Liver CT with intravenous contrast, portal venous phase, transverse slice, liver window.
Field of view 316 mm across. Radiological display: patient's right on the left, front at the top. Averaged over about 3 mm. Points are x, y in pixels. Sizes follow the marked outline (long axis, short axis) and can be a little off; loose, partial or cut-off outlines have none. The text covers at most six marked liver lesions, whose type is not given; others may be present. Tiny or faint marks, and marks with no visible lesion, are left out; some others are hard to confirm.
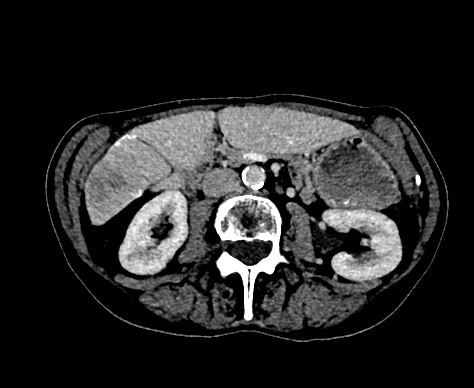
Findings: A mildly hypoattenuating mass lesion is seen in the right liver lobe. It is hypoattenuating to the liver parenchyma by about 15 HU (75 versus 90 HU). Location on the image: (107, 181).
Impression: Mildly hypoattenuating mass lesion in the right liver lobe on this slice.